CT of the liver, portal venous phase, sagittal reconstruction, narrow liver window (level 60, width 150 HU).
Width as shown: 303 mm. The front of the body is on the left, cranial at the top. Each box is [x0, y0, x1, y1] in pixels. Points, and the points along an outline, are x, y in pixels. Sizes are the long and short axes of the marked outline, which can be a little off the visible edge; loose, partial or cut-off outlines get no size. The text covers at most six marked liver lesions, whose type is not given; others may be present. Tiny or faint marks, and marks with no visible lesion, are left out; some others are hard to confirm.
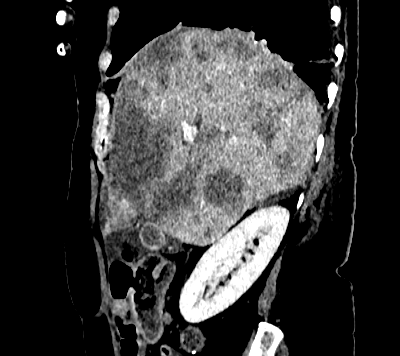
This plane shows at least seven marked areas, which belong to at least four liver lesions. (1a) Large hypoattenuating, poorly enhancing part, in the liver, at (141, 169). (1b) Faintly hypoattenuating part in the right lobe, toward the back, at (273, 87). (1c) 39 by 33 mm round hypoattenuating, poorly enhancing part in the right liver lobe, within [202, 168, 243, 217]. (1d) Round hypoattenuating part, 19 by 16 mm, in the right lobe, within [234, 41, 257, 61]. (2) Hypoattenuating focal lesion, in the right lobe, posteriorly, at (286, 161). (3) 10 by 7 mm oval hypoattenuating lesion in the right liver lobe, within [215, 41, 226, 49]. Part 1a measures about 45 HU against about 75 HU in the liver around it. It could be a cluster of lesions or two adjacent lesions that have merged.